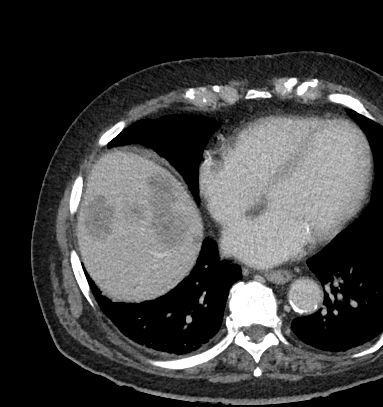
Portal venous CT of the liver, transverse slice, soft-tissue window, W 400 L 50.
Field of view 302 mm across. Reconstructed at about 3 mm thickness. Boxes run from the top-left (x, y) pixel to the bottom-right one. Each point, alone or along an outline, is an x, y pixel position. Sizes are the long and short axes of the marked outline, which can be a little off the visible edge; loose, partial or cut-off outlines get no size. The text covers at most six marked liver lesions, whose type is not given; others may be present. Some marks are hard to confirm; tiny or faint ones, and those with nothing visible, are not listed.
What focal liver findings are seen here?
This slice shows two marked areas that join into one lesion outside it. (1a) Lobulated hypoattenuating part, 60 by 44 mm overall, mainly in the right lobe, outline 156,173 162,173 172,180 177,197 174,206 183,215 187,225 184,239 177,245 169,246 160,242 147,218 137,219 127,217 124,214 124,209 127,205 134,203 143,204 146,201 149,191 147,180. (1b) Poorly enhancing, hypoattenuating part, 36 by 28 mm, in the right liver lobe, outline 98,195 103,196 114,207 116,212 116,217 112,225 111,232 104,239 98,239 91,236 86,231 82,222 82,212 84,205.
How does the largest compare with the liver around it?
Part 1a's attenuation is about 60 HU; the adjacent liver is about 95 HU. Its outline is notched, as when neighboring lesions touch.